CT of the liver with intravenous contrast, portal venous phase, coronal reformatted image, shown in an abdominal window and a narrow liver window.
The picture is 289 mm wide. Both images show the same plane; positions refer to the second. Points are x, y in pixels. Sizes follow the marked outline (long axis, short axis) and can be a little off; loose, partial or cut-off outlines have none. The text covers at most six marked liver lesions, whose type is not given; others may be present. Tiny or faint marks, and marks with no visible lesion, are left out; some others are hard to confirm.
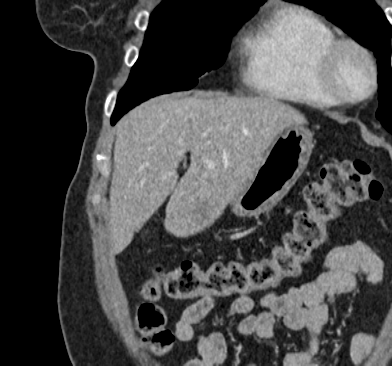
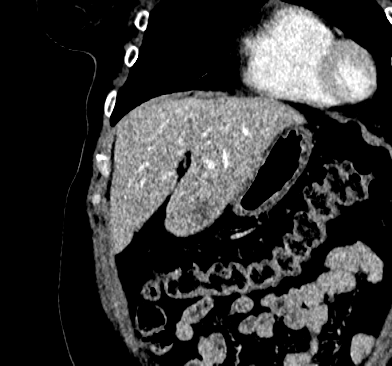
Findings: There is a hypoattenuating lesion in the liver. It measures about 50 HU against about 80 HU in the liver around it. Position: (201, 206).
IMPRESSION: Hypoattenuating lesion in the liver on this plane.